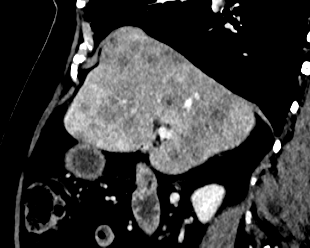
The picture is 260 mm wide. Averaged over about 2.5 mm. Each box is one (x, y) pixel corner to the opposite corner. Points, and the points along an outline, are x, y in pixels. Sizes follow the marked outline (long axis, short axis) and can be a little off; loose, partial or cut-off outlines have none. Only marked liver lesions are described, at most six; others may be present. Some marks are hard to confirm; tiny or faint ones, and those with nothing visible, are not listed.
Portal venous liver CT, sagittal reformatted image, narrow liver window (level 70, width 180 HU).
On this image: There are at least five marked areas on this plane; they are parts of at least three liver lesions. (1a) Large part with heterogeneous enhancement, in the liver, at (116, 82). (1b) Large slightly hypoattenuating part mainly in the right lobe, at (214, 120). (1c) Hypoattenuating part, in the liver, at (175, 99). (2) Hypoattenuating lesion in the liver, at (175, 59). (3) Hypoattenuating focal lesion in the liver, at (151, 59). Part 1a's outline is notched, as when neighboring lesions touch.
Impression: Multiple liver lesions.